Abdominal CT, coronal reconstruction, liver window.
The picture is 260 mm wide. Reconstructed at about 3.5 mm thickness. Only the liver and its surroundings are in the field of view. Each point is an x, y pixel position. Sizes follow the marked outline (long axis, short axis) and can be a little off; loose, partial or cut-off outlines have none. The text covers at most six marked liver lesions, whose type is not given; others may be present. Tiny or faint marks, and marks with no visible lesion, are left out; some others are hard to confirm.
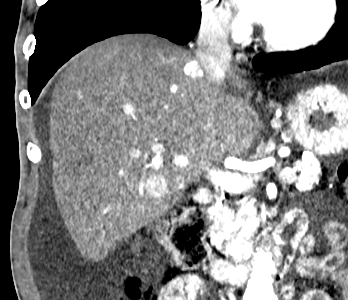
{"findings": "This plane shows at least five marked liver lesions. (1) Hyperattenuating lesion, 20 by 17 mm, mostly in the right hepatic lobe, at (155, 185). (2) Hyperattenuating focal lesion, 13 by 11 mm, in the liver, at (191, 68). (3) 12 by 10 mm hyperattenuating lesion in the liver, at (180, 159). (4) 7 by 4 mm hyperattenuating lesion in the liver, at (172, 88). (5) Hyperattenuating focal lesion, in the right liver lobe, at (133, 155).", "appearance": "Lesion 1 is hyperattenuating to the liver parenchyma by about 40 HU (95 versus 55 HU).", "impression": "Multiple liver lesions, up to 2.0 cm here. All are hyperattenuating to the liver."}